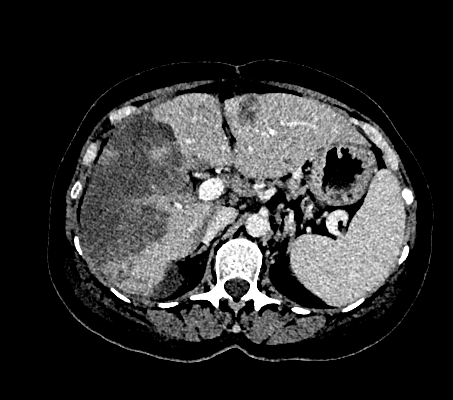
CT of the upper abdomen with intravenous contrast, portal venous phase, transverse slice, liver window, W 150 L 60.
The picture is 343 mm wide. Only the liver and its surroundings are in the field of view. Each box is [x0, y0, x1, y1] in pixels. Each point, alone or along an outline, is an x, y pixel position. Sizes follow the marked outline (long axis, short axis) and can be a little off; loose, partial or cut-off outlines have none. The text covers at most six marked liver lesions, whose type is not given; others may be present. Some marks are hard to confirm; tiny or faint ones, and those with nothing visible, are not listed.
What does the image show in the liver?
This slice shows at least two marked liver lesions. (1) Lobulated hypoattenuating, poorly enhancing mass lesion mainly in the right lobe, 13.2 x 7.2 cm overall, within [78, 111, 188, 282]. (2) Oval poorly enhancing, hypoattenuating lesion, 2.3 x 1.7 cm, in the left hepatic lobe, outline 250,95 253,95 257,98 259,104 258,117 252,123 241,123 238,119 239,105 244,98.
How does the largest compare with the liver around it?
Lesion 1's attenuation is about 35 HU; the adjacent liver is about 75 HU. Its outline is notched, as when neighboring lesions touch.